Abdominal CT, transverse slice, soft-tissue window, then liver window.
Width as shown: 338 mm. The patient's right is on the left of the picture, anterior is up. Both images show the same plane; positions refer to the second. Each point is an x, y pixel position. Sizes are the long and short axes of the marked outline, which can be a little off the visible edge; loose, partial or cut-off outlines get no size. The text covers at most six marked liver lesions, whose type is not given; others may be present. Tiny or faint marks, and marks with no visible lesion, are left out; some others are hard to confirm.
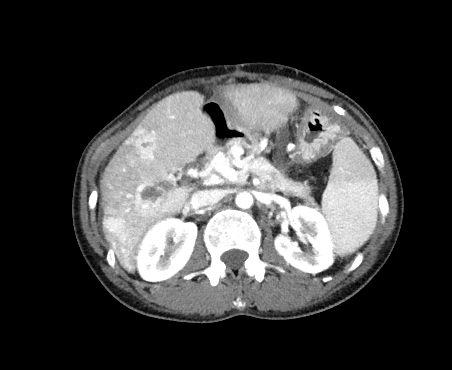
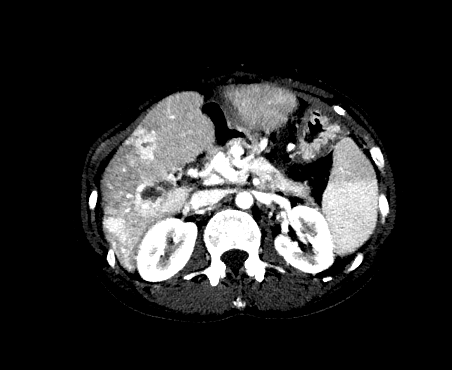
This slice shows three marked areas, which belong to two liver lesions. (1a) Faintly hypoattenuating part in the right liver lobe, at (123, 178). (1b) 25 by 13 mm hypoattenuating part in the right liver lobe, at (156, 190). (2) Hypoattenuating lesion in the right liver lobe, at (145, 144). Part 1a is hypoattenuating to the liver parenchyma by about 15 HU (135 versus 150 HU).